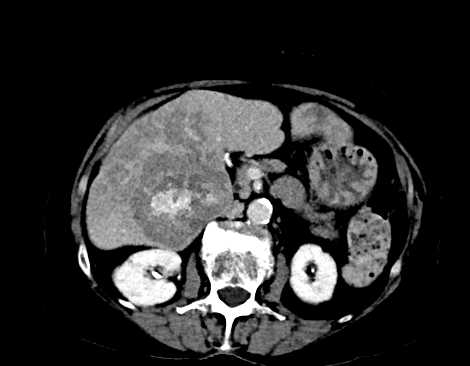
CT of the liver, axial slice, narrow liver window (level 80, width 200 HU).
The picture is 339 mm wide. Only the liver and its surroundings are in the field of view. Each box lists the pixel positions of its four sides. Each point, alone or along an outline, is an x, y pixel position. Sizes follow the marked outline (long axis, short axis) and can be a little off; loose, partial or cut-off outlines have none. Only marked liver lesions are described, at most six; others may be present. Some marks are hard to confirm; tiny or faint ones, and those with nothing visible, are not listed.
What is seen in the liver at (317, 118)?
Hypoattenuating lesion in the left lobe. It is larger on the slices above. It measures about 70 HU against about 90 HU in the liver around it.
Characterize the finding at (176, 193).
Large lobulated hypoattenuating mass in the liver. It measures about 80 HU against about 100 HU in the liver around it. It is heterogeneous, ranging from about 65 to 125 HU. It could be a cluster of lesions or two adjacent lesions that have merged.